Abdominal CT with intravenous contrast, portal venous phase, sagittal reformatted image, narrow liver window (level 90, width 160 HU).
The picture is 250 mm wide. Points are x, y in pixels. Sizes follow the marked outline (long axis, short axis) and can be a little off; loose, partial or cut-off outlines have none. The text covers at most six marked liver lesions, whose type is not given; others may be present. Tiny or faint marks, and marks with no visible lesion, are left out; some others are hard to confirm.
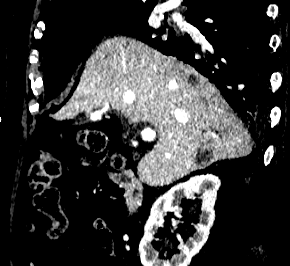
On this image: Three focal liver lesions are marked on this plane. (1) 18 by 16 mm round hypoattenuating, poorly enhancing lesion in the right liver lobe, toward the back, at (204, 155). (2) Rounded hypoattenuating, poorly enhancing lesion, 11 by 10 mm, in the right liver lobe, at (192, 79). (3) Hypoattenuating lesion, in the right liver lobe, posteriorly, at (203, 100). This plane passes near its edge. Lesion 1 is hypoattenuating to the liver parenchyma by about 65 HU (50 versus 115 HU).
Summary: Three liver lesions in the right lobe, the largest 1.8 cm on this plane. All are hypoattenuating to the liver.